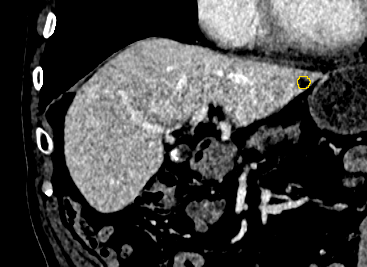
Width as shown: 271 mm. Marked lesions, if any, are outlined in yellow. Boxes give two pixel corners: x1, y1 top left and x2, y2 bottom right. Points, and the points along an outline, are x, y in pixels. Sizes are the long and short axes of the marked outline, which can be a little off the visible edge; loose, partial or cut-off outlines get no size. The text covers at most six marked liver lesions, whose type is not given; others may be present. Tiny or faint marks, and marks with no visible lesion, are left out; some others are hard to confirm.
CT of the liver with intravenous contrast, portal venous phase, coronal reformat, liver window.
Description: This plane shows a hypoattenuating focal lesion in the left liver lobe, subcapsular, about 0.9 cm.
Conclusion: Hypoattenuating focal lesion in the left liver lobe, up to 9 mm here.